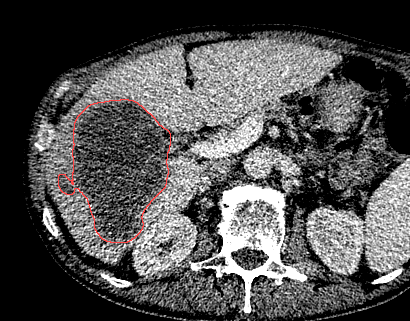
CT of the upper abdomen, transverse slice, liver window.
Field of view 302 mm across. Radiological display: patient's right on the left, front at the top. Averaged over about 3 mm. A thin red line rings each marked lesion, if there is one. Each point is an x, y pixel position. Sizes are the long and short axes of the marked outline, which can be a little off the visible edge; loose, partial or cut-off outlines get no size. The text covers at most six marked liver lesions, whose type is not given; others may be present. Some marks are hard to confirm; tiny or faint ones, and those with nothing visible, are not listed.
FINDINGS: Hypoattenuating mass in the right liver lobe, about 10.5 x 7.3 cm. Its attenuation is about 35 HU; the adjacent liver is about 80 HU.
Impression: Hypoattenuating mass in the right liver lobe, up to 10.5 cm here.